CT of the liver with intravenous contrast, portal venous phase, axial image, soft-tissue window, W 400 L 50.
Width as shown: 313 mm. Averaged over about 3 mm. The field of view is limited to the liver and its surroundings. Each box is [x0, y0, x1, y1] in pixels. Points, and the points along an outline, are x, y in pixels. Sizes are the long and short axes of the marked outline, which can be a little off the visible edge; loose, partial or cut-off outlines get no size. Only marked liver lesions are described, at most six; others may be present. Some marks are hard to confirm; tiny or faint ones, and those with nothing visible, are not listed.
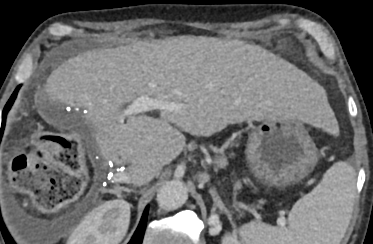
There is a hypoattenuating focal lesion in the liver. This slice passes near its upper end. It lies at (127, 165).